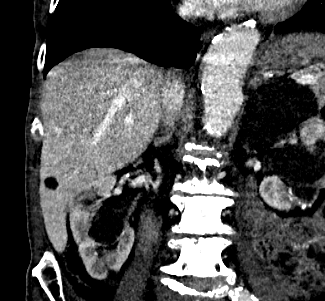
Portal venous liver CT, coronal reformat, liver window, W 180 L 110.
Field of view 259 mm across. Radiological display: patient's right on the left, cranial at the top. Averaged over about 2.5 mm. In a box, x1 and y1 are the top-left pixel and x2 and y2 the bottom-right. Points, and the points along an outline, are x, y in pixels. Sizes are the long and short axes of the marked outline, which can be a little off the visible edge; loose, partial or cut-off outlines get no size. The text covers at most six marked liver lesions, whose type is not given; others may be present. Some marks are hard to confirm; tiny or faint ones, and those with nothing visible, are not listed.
- Findings: There is a rounded hypoattenuating focal lesion in the right hepatic lobe, measuring about 1.2 x 1.0 cm.
- Appearance: Its margin is well defined.
- Position: x1=45 y1=176 x2=57 y2=188.
- Impression: Rounded hypoattenuating focal lesion in the right hepatic lobe, 1.2 cm on this plane.